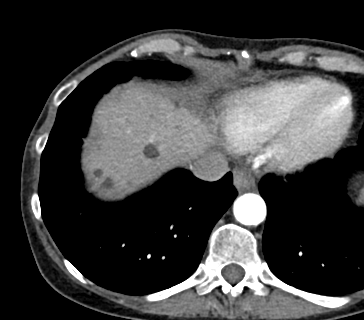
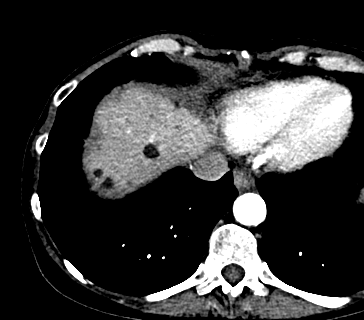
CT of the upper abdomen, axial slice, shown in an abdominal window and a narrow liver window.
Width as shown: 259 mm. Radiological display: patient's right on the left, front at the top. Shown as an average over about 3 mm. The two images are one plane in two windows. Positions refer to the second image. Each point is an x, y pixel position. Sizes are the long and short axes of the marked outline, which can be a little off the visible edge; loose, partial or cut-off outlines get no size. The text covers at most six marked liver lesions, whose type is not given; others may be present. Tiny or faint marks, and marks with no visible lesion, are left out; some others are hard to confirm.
- Findings: Three marked liver lesions are seen on this slice. (1) Rounded hypoattenuating focal lesion, 12 x 11 mm, in the liver, at (151, 151). (2) Hypoattenuating focal lesion, 7 mm, in the right hepatic lobe, at (98, 173). (3) Hypoattenuating lesion, 7 mm, in the right lobe, at (107, 183). Lesions 2 and 3 are too small to characterize.
- Appearance: Lesion 1's attenuation is about 5 HU; the adjacent liver is about 85 HU. It is well defined.
- Impression: Multiple liver lesions, up to 1.2 cm here. All are hypoattenuating to the liver.